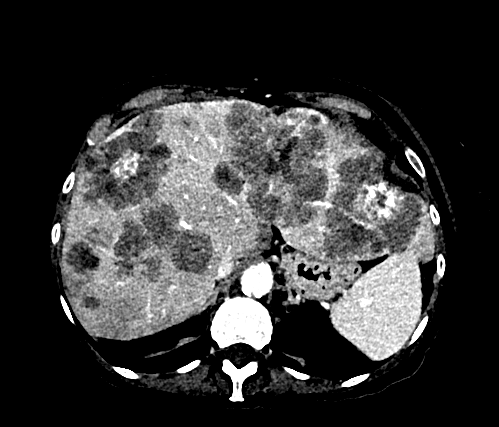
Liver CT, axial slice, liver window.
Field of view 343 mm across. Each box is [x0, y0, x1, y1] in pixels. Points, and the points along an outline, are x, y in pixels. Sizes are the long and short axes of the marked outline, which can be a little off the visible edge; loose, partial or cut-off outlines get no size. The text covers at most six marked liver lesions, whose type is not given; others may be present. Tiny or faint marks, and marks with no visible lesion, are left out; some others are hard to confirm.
Findings: This slice shows at least five marked areas, which belong to at least three liver lesions. (1a) Hypoattenuating part, 15.2 x 8.0 cm overall, mostly in the left hepatic lobe, within [214, 102, 418, 259]. (1b) Hypoattenuating part in the liver, 11.4 x 7.6 cm overall, within [83, 115, 212, 280]. (2) Round hypoattenuating lesion, 2.4 x 2.2 cm, in the right lobe, within [66, 241, 99, 273]. (3) 1.2 x 0.9 cm hypoattenuating lesion in the right hepatic lobe, posteriorly, within [83, 296, 100, 308]. (1c) 0.5 cm hypoattenuating part in the left hepatic lobe, within [183, 120, 189, 126]. Part 1a's attenuation is about 95 HU; the adjacent liver is about 135 HU. Its attenuation is heterogeneous, from about 60 to 150 HU. It could be a cluster of lesions or two adjacent lesions that have merged.
IMPRESSION: Multiple liver lesions in both lobes, up to 15.2 cm here. All are hypoattenuating to the liver.